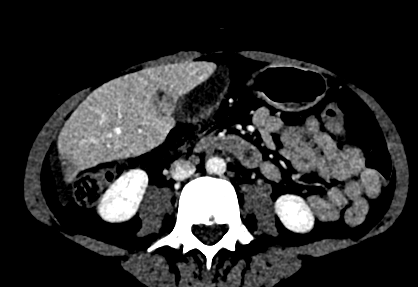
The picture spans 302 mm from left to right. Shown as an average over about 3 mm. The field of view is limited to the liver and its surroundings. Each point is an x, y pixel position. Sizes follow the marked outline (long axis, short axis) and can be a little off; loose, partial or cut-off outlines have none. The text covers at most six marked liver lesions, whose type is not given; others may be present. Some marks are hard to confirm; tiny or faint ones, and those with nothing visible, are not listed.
Liver CT, portal venous phase, transverse slice, narrow liver window (level 90, width 160 HU).
Two marked liver lesions are seen on this slice. (1) 20 by 17 mm rounded hypoattenuating lesion in the liver, at (163, 102). (2) Hypoattenuating lesion, in the right liver lobe, at (68, 165). Lesion 1 is hypoattenuating to the liver parenchyma by about 25 HU (80 versus 105 HU).